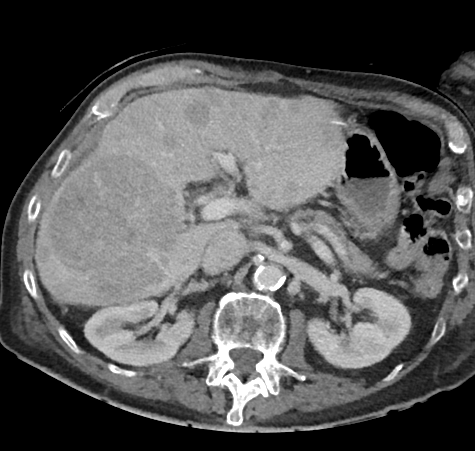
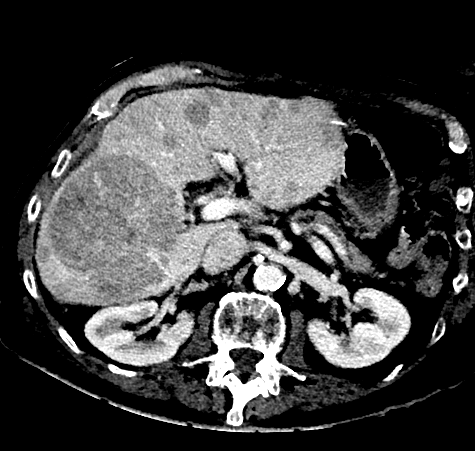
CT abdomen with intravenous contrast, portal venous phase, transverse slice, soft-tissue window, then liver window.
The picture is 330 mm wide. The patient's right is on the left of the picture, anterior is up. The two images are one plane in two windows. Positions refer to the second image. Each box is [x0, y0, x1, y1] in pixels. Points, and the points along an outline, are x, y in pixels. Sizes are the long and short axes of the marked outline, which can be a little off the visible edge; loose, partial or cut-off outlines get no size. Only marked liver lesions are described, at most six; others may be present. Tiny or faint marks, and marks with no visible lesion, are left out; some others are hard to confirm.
On this image: There are at least three marked areas on this slice; they are parts of at least two liver lesions. (1) Hypoattenuating lesion, 103 x 92 mm, mainly in the right lobe, within [46, 154, 181, 300]. (2a) 20 x 19 mm rounded hypoattenuating part in the left lobe, within [184, 100, 209, 126]. (2b) Round hypoattenuating part, 11 x 10 mm, in the liver, within [162, 133, 177, 147]. Lesion 1's attenuation is about 85 HU; the adjacent liver is about 110 HU.
IMPRESSION: Multiple liver lesions in both lobes, up to 10.3 cm here. All are hypoattenuating to the liver.